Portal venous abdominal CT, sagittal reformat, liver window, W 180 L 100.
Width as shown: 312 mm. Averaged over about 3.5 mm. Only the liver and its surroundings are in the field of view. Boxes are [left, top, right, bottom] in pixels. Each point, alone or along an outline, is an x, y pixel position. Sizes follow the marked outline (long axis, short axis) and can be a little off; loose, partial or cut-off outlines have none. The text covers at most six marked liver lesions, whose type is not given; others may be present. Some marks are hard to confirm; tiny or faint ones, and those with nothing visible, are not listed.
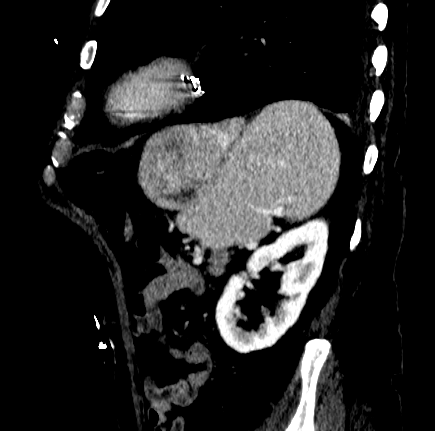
Description: There is a mass lesion with heterogeneous enhancement in the left hepatic lobe, subcapsular, measuring about 6.6 x 5.6 cm. It ranges from about 65 to 125 HU. Location on the image: [139, 127, 223, 205].
Impression: Mass lesion with heterogeneous enhancement, 6.6 cm, in the left hepatic lobe.